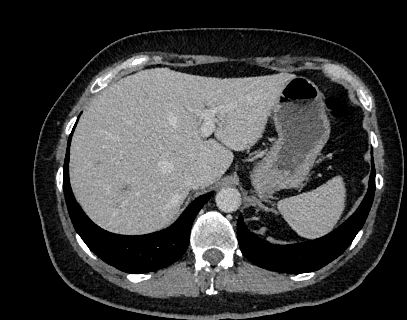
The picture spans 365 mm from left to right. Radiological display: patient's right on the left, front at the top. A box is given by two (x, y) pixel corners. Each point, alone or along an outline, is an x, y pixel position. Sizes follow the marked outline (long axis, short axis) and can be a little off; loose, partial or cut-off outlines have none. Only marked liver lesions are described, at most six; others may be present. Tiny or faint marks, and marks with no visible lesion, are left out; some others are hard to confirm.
Portal venous liver CT, transverse slice, soft-tissue window, W 350 L 50.
Findings: This slice shows at least two marked liver lesions. (1) 11 x 10 mm rounded poorly enhancing, hypoattenuating lesion in the right liver lobe, within (119, 184)-(130, 195). (2) Hypoattenuating lesion, 6 mm, in the right hepatic lobe, within (94, 161)-(100, 165). Lesion 2 is too small to characterize. Lesion 1's attenuation is about 55 HU; the adjacent liver is about 90 HU.
Impression: Multiple liver lesions in the right lobe, up to 1.1 cm here.